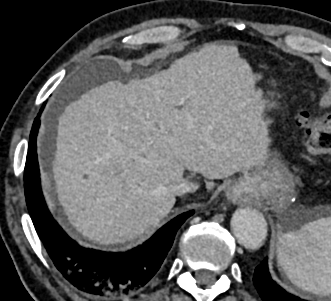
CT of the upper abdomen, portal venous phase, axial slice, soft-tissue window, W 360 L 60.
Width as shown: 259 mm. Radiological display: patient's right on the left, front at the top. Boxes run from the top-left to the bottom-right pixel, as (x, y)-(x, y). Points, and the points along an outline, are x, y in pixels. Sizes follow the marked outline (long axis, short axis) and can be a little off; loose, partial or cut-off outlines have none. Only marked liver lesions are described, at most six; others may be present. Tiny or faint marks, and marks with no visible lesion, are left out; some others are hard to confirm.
FINDINGS: This slice shows a hypoattenuating focal lesion in the right liver lobe, about 0.4 cm. It is too small to characterize. Location on the image: (83, 174)-(87, 178).
IMPRESSION: Hypoattenuating focal lesion in the right liver lobe, 4 mm on this slice.